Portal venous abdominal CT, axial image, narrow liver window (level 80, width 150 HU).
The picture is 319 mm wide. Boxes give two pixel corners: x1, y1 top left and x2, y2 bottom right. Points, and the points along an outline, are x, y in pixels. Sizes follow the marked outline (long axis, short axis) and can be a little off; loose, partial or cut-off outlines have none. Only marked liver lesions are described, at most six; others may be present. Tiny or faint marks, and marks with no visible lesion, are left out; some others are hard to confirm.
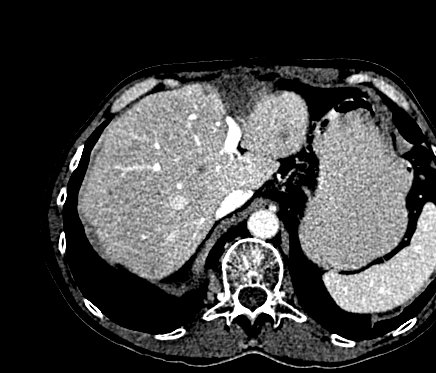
At least two marked liver lesions are seen on this slice. (1) 0.7 cm hypoattenuating lesion in the left hepatic lobe, within x1=280 y1=131 x2=288 y2=138. (2) Hypoattenuating lesion, 0.5 cm, in the liver, within x1=198 y1=166 x2=204 y2=172. At this size, both are too small to characterize.